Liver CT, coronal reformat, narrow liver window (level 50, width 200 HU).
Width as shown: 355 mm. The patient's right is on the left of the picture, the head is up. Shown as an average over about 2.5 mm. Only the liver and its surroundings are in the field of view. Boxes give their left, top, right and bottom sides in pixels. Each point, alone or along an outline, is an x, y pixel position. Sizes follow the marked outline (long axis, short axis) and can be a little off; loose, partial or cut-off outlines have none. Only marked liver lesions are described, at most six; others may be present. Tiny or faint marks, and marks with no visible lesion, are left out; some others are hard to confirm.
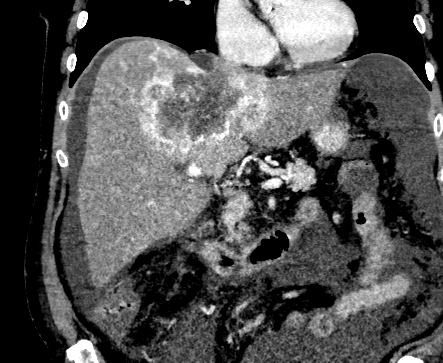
Description: Large heterogeneous mass lesion in the liver. Its attenuation is heterogeneous, from about 15 to 115 HU. It may consist of adjoining lesions. Location on the image: (198, 103).
Conclusion: Large heterogeneous mass lesion in the liver.